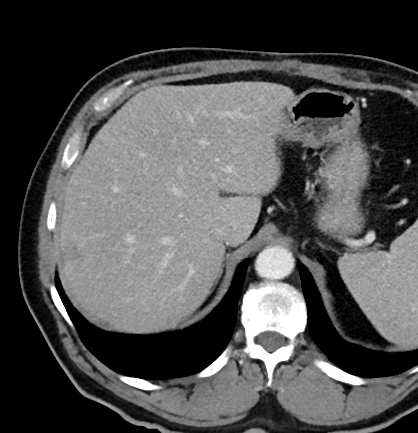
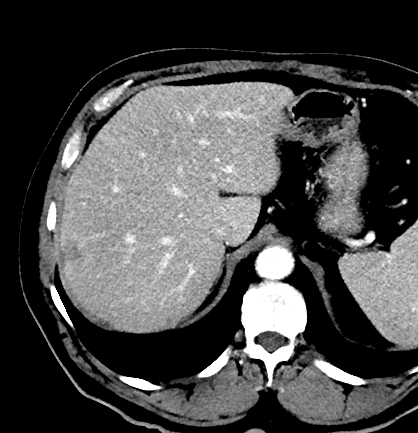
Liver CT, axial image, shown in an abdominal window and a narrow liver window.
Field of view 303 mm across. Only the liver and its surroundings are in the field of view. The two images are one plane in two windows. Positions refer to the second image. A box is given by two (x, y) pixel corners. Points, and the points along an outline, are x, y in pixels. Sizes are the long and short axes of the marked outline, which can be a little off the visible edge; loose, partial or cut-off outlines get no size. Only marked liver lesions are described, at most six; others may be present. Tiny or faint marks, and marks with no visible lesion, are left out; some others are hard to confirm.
Findings: There is a slightly hypoattenuating lesion in the right lobe. It is larger on the slices below. Its attenuation is about 70 HU; the adjacent liver is about 85 HU. Location on the image: (71, 252).
IMPRESSION: Slightly hypoattenuating lesion in the right lobe on this slice.